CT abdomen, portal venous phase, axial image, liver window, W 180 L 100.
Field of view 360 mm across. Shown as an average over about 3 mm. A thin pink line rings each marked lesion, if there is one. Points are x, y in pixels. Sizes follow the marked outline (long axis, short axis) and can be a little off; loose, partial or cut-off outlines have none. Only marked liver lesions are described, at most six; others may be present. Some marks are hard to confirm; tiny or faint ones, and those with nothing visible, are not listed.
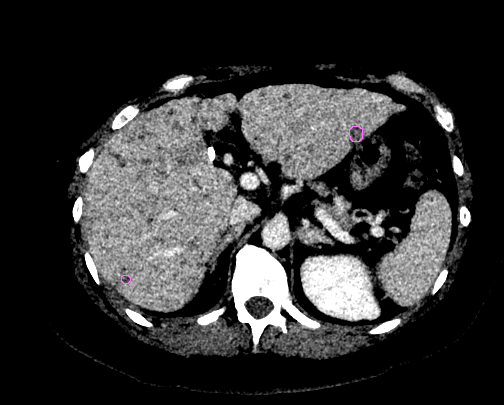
Two focal liver lesions are marked on this slice. (1) 10 x 9 mm rounded hypoattenuating lesion in the left hepatic lobe, at (356, 133). (2) 6 mm hypoattenuating lesion in the right liver lobe, posteriorly, at (125, 279). At this size, lesion 2 is too small to characterize. Lesion 1 is hypoattenuating to the liver parenchyma by about 35 HU (75 versus 110 HU).